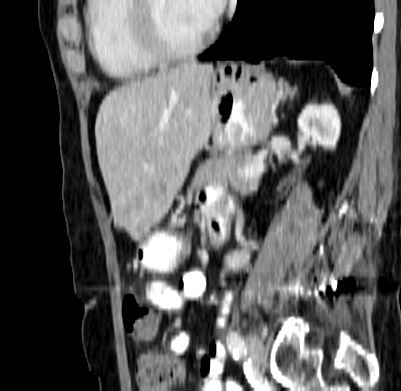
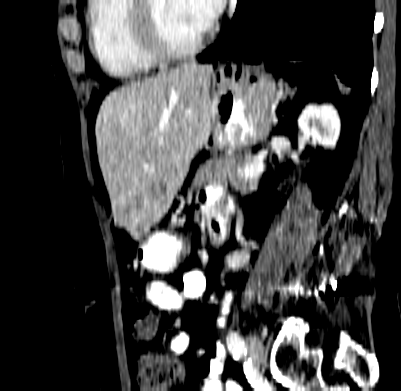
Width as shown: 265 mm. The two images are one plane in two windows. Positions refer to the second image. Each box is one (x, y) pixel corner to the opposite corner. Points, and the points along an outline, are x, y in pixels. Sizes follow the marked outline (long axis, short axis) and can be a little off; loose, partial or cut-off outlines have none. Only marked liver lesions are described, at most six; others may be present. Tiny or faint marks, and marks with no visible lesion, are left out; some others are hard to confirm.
CT of the upper abdomen with intravenous contrast, portal venous phase, sagittal reformatted image, shown in an abdominal window and a narrow liver window.
Description: Rounded slightly hypoattenuating lesion in the left liver lobe, about 1.1 x 1.1 cm. It measures about 110 HU against about 125 HU in the liver around it. Its bounding box is (151, 182) to (165, 194).
Summary: Rounded slightly hypoattenuating lesion, 1.1 cm, in the left liver lobe.